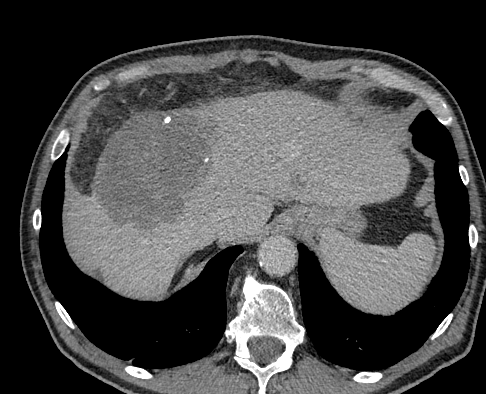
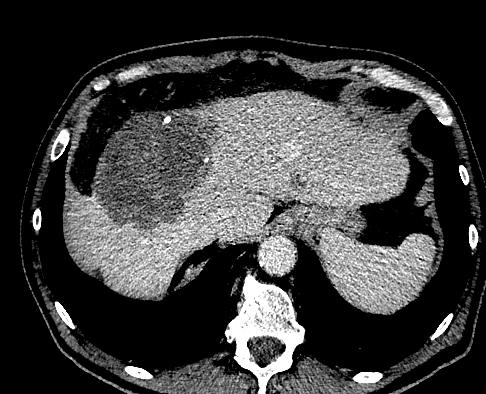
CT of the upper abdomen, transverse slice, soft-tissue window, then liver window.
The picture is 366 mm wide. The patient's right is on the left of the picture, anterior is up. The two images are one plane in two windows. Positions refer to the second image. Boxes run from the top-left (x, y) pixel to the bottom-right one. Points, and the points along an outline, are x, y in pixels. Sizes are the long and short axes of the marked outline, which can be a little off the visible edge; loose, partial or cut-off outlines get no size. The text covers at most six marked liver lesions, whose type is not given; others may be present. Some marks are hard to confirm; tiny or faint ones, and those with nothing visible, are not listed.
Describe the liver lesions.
There is a hypoattenuating mass mainly in the right lobe, abutting the liver capsule, measuring about 106 x 77 mm.
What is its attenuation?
It measures about 35 HU against about 85 HU in the liver around it. It contains markedly hyperattenuating material (over 500 HU) at (165, 121).
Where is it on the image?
Its edge follows 178,112 191,113 214,125 209,137 204,177 185,195 183,212 173,221 161,221 149,228 140,228 131,222 116,223 95,193 103,153 125,123 134,116 141,113 170,116.